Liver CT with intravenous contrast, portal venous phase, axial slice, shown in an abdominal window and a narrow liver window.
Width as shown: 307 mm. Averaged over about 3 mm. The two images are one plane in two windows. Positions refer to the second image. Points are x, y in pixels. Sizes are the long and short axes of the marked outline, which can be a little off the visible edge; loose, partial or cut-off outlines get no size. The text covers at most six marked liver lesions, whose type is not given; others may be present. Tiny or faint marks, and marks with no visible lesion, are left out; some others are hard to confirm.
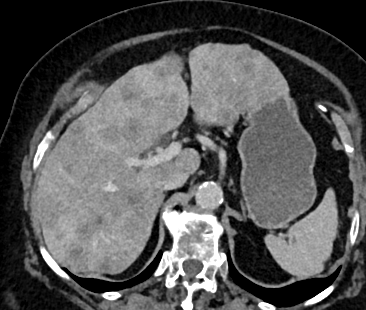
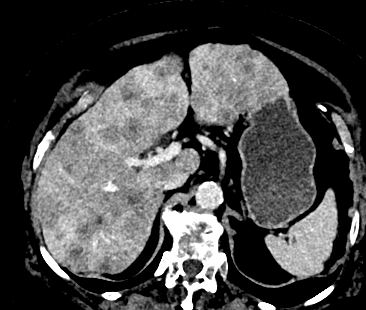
Description: This slice shows eight marked areas, which belong to four liver lesions. (1a) Large hypoattenuating part mainly in the right lobe, at (133, 209). (1b) Large lobulated slightly hypoattenuating part, in the left lobe, at (243, 85). (1c) Large slightly hypoattenuating part, mainly in the left lobe, at (165, 107). (1d) Hypoattenuating part, in the liver, at (130, 130). (2) Hypoattenuating focal lesion, in the left lobe, at (169, 66). (3) Faintly hypoattenuating focal lesion, in the right liver lobe, toward the back, at (53, 209). Part 1a is hypoattenuating to the liver parenchyma by about 25 HU (75 versus 100 HU). It may consist of adjoining lesions.
Summary: Multiple liver lesions in both lobes. All are hypoattenuating to the liver.